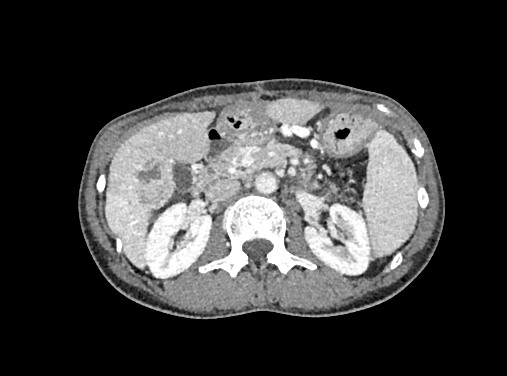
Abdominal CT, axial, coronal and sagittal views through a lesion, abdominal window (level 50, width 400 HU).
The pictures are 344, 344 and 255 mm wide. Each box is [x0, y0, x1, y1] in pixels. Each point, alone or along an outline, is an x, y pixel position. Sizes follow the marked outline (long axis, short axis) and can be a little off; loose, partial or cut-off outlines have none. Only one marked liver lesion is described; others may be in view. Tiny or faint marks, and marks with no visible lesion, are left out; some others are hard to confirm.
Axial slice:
There is a lobulated hypoattenuating mass lesion in the right lobe, measuring about 3.2 x 1.7 cm overall. Its attenuation is about 120 HU; the adjacent liver is about 155 HU. Its attenuation is heterogeneous, from about 45 to 160 HU. Its outline is notched, as when neighboring lesions touch. Position: [137, 159, 167, 204].
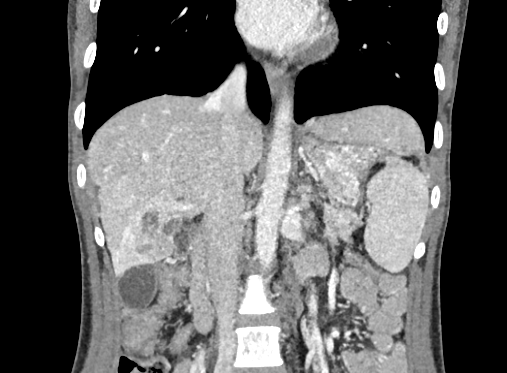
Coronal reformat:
Position: (155, 245).
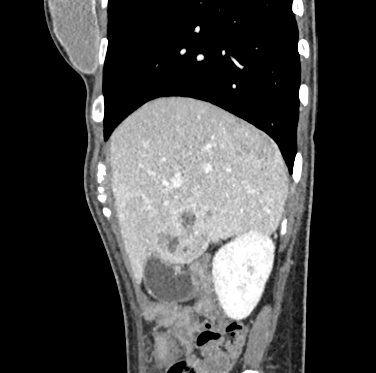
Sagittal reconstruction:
It lies at (190, 244).
IMPRESSION: Lobulated hypoattenuating mass lesion in the right lobe.